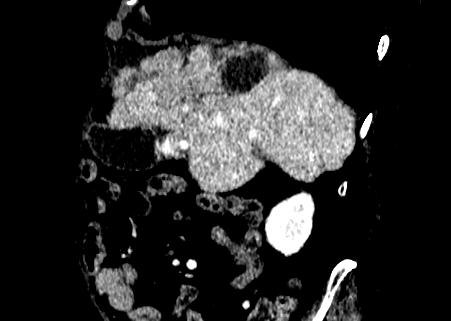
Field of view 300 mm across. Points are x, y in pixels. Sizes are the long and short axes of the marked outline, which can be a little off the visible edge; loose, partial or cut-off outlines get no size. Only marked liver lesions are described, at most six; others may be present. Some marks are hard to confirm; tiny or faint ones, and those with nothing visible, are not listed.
CT of the liver with intravenous contrast, portal venous phase, sagittal reconstruction, liver window.
There is a hypoattenuating mass lesion in the right hepatic lobe, subcapsular. It is hypoattenuating to the liver parenchyma by about 95 HU (50 versus 145 HU). It is partially enhancing, ranging from about 25 to 120 HU. It lies at (242, 67).